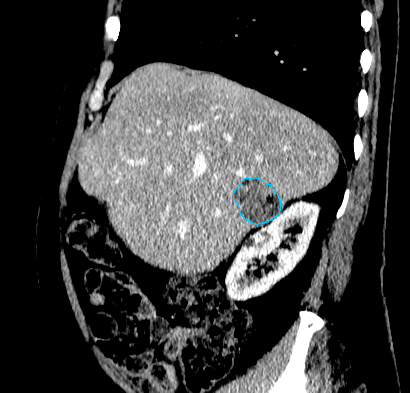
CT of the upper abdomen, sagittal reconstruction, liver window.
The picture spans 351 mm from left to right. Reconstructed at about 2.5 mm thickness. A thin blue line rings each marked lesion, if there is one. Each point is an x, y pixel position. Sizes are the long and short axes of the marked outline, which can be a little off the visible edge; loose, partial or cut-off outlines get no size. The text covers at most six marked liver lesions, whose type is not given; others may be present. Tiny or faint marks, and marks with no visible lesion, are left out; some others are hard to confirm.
FINDINGS: There is a hypoattenuating lesion in the right lobe, measuring about 41 x 35 mm. It measures about 40 HU against about 70 HU in the liver around it.
IMPRESSION: Hypoattenuating lesion in the right lobe, 4.1 cm on this plane.